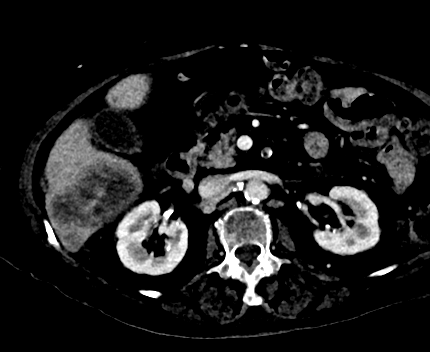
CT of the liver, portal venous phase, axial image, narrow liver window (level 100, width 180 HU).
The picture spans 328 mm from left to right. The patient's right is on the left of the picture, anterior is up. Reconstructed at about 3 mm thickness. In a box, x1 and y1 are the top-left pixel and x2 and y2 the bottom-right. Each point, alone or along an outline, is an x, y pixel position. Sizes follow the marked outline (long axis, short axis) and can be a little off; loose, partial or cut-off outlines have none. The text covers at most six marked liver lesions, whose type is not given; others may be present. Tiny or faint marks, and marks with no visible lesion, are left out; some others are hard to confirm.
Description: One marked liver lesion appears as two separate parts on this slice. (1a) Large oval hypoattenuating part, in the right lobe, at (102, 189). It is larger on the slices above. (1b) Hypoattenuating part in the right hepatic lobe, posteriorly, at (74, 241). It is larger on the slices above. Part 1a measures about 55 HU against about 105 HU in the liver around it. It is partially enhancing, ranging from about 30 to 85 HU.